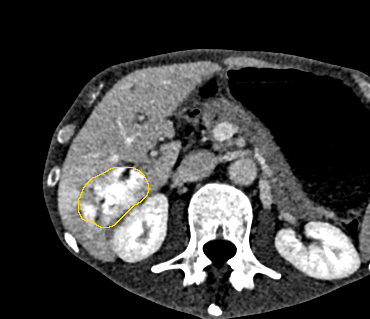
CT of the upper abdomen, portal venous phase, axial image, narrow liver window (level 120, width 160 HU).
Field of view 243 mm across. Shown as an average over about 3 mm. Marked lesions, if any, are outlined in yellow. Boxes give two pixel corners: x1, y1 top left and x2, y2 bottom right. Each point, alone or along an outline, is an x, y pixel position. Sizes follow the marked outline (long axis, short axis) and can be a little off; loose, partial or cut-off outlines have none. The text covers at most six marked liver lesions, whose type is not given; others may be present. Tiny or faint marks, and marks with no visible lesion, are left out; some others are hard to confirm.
There is a heterogeneous mass lesion in the right lobe, measuring about 48 x 32 mm.